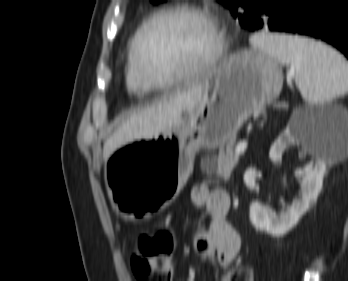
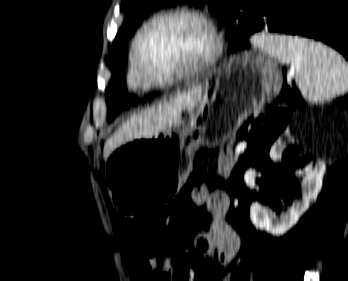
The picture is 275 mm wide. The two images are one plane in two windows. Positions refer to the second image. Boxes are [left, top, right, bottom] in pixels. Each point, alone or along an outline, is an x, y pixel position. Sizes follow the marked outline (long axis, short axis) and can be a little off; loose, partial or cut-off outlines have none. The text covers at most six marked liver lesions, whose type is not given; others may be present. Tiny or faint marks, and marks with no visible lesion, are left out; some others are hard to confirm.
Portal venous abdominal CT, sagittal reformatted image, soft-tissue window, then liver window.
Findings: There is a hypoattenuating lesion in the liver, measuring about 8 mm. At this size it is too small to characterize. Its bounding box is [181, 111, 189, 119].
Conclusion: Hypoattenuating lesion, 8 mm, in the liver.